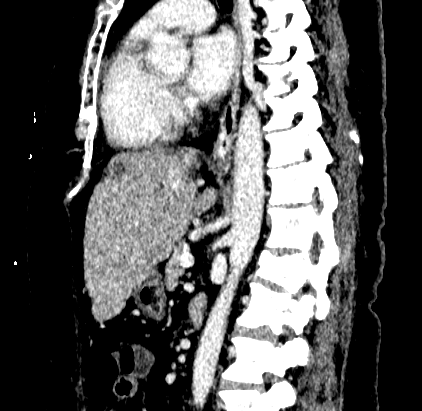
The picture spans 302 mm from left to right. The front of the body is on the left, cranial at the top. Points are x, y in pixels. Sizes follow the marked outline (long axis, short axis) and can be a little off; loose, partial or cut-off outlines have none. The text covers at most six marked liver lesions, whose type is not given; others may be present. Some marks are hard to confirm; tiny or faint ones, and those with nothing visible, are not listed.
Portal venous liver CT, sagittal reconstruction, liver window.
FINDINGS: There is a hypoattenuating lesion in the left lobe, measuring about 12 x 11 mm. Its attenuation is about 40 HU; the adjacent liver is about 90 HU. Position: (118, 169).
Summary: Hypoattenuating lesion, 1.2 cm, in the left lobe.